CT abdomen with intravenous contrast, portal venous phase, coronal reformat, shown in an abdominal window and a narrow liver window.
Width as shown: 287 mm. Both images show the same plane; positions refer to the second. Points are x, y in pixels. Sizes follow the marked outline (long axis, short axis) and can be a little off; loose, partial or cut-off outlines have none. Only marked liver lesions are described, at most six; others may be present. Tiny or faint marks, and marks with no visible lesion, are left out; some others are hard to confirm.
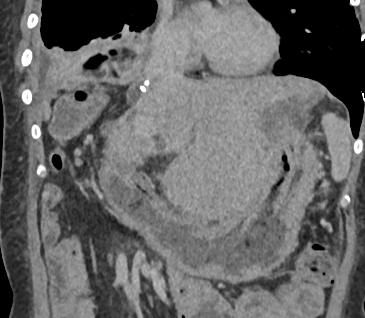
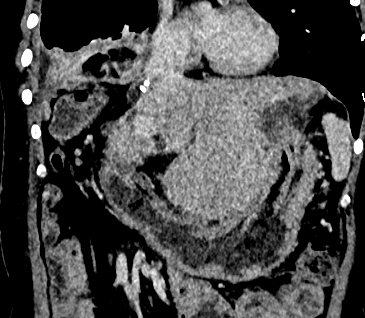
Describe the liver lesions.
This plane shows a hypoattenuating, poorly enhancing lesion in the liver, about 5.4 x 2.7 cm.
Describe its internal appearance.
It measures about 40 HU against about 75 HU in the liver around it.